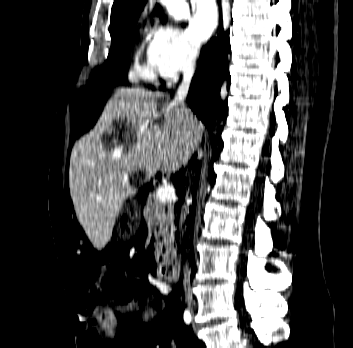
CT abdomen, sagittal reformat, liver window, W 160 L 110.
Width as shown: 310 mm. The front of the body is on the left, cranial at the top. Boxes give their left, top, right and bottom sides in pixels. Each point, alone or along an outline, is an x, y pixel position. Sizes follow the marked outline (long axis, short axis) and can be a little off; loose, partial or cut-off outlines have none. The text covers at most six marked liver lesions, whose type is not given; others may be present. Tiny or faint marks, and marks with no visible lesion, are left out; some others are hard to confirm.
On this image: There are four marked areas on this plane; they are parts of two liver lesions. (1a) Hypoattenuating part, in the left lobe, at (123, 135). This plane passes near its edge. (2) 19 x 16 mm round hypoattenuating lesion in the left lobe, subcapsular, outline (135, 168) (141, 168) (142, 171) (145, 171) (146, 181) (144, 182) (142, 187) (132, 187) (132, 185) (130, 184) (129, 174) (131, 173) (131, 171) (134, 171). (1b) Hypoattenuating part in the liver, at (161, 102). This plane passes near its edge. (1c) Hypoattenuating part, in the liver, at (161, 119). This plane passes near its edge. Part 1a measures about 70 HU against about 125 HU in the liver around it.
Impression: Multiple liver lesions. All are hypoattenuating to the liver.